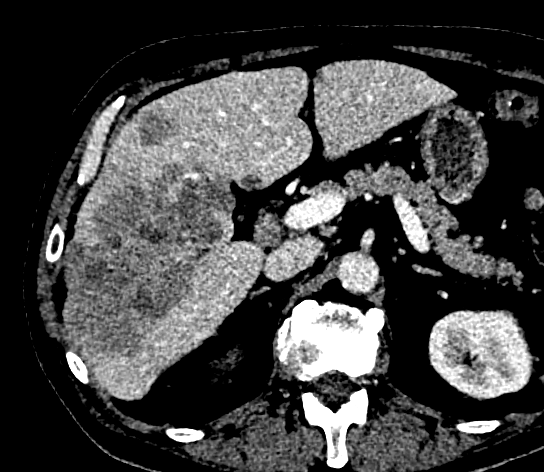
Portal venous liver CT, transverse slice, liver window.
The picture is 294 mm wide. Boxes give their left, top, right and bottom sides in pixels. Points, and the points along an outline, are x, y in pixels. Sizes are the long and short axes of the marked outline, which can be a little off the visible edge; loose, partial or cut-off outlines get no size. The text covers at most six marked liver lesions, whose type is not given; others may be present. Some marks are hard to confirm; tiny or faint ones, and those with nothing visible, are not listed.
{"findings": "There are three marked areas on this slice; they are parts of two liver lesions. (1a) 11.8 x 6.6 cm hypoattenuating part in the right hepatic lobe, outline (169, 165) (189, 170) (200, 167) (227, 179) (233, 204) (223, 224) (223, 235) (195, 262) (188, 289) (151, 328) (138, 352) (125, 355) (95, 350) (68, 324) (67, 250) (75, 240) (93, 237) (93, 215) (112, 193) (134, 178) (152, 180). (1b) 2.0 x 1.9 cm round hypoattenuating part in the right lobe, anteriorly, outline (151, 110) (164, 114) (174, 122) (171, 134) (157, 144) (145, 143) (139, 131) (142, 116) (145, 112). (2) 1.0 x 0.6 cm ovoid poorly enhancing, hypoattenuating lesion in the liver, subcapsular, outline (247, 176) (258, 178) (260, 181) (259, 184) (257, 186) (245, 185) (243, 180).", "appearance": "Part 1a is hypoattenuating to the liver parenchyma by about 30 HU (70 versus 100 HU).", "impression": "Multiple liver lesions, up to 11.8 cm here. All are hypoattenuating to the liver."}